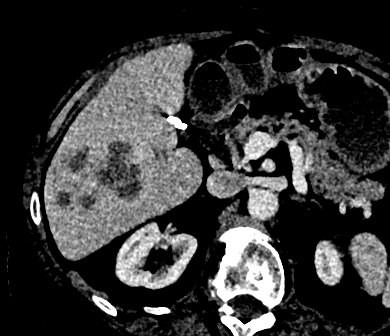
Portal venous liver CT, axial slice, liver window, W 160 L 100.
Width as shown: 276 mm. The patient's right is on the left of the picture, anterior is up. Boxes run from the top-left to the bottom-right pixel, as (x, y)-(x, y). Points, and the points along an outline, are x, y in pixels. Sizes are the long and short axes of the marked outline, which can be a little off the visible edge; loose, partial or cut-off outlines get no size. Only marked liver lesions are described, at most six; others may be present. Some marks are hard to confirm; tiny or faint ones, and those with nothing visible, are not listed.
This slice shows four marked areas that join into one lesion outside it. (1a) Hypoattenuating part, in the right lobe, at (117, 172). It is larger on the slices below. (1b) Ovoid hypoattenuating, poorly enhancing part in the right hepatic lobe, at (76, 163). This slice passes near its upper end. (1c) Hypoattenuating, poorly enhancing part in the right liver lobe, at (64, 199). This slice passes near its upper end. (1d) Rounded hypoattenuating, poorly enhancing part, in the right lobe, at (86, 201). It is larger on the slices below. Part 1a's attenuation is about 60 HU; the adjacent liver is about 110 HU.